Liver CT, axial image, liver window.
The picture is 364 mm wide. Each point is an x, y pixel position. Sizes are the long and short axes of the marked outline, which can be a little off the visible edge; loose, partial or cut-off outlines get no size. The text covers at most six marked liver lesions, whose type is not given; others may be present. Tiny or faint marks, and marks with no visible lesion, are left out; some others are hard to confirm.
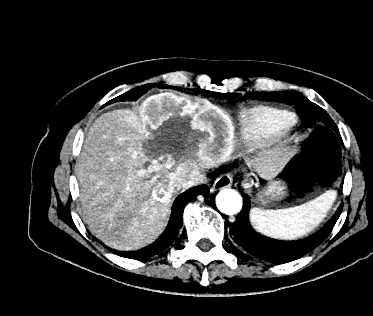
Description: One marked liver lesion appears as two separate parts on this slice. (1a) Large lobulated faintly hypoattenuating part, in the liver, at (181, 137). (1b) Hypoattenuating part, in the liver, at (152, 173). Part 1a's attenuation is about 65 HU; the adjacent liver is about 80 HU. Its attenuation is heterogeneous, from about 25 to 105 HU. It could be a cluster of lesions or two adjacent lesions that have merged.